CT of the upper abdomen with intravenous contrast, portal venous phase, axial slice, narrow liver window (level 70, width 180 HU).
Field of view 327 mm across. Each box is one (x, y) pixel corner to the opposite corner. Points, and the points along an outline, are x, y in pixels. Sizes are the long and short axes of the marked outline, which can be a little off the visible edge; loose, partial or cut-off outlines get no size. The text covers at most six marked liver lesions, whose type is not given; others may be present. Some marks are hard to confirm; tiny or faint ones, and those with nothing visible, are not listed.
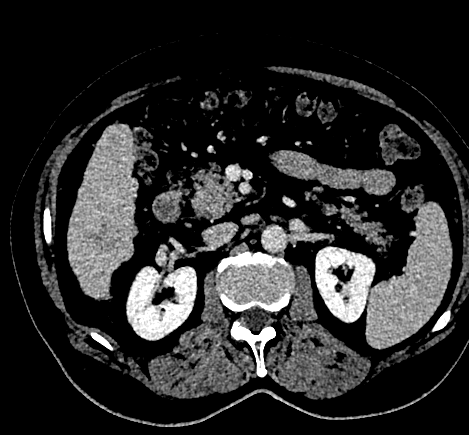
{"findings": "There is a rounded slightly hypoattenuating lesion in the right liver lobe, measuring about 2.1 x 1.8 cm.", "appearance": "It is hypoattenuating to the liver parenchyma by about 15 HU (75 versus 90 HU).", "position": "Its outline runs through 103,224 116,229 119,236 119,239 114,246 107,249 99,248 90,237 90,235.", "impression": "Rounded slightly hypoattenuating lesion in the right liver lobe, up to 2.1 cm here."}